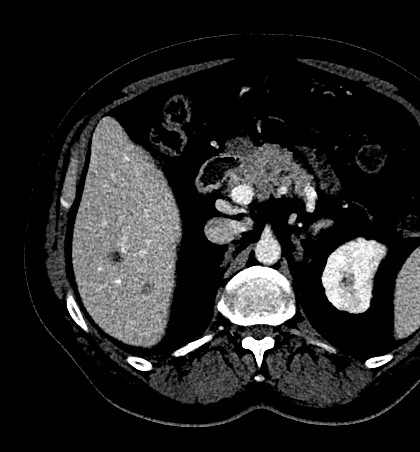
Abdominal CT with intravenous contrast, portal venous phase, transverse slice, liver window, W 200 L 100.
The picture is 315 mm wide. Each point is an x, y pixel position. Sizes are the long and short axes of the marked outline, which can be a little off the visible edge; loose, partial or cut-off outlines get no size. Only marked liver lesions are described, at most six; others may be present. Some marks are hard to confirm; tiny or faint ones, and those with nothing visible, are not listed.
- Findings: This slice shows two marked liver lesions. (1) Poorly enhancing, hypoattenuating focal lesion, 12 x 10 mm, in the right liver lobe, at (115, 257). (2) 9 x 7 mm hypoattenuating lesion in the right lobe, at (147, 288).
- Appearance: Lesion 1 is hypoattenuating to the liver parenchyma by about 70 HU (45 versus 115 HU). Its margin is well defined.
- Impression: Multiple liver lesions in the right lobe, up to 1.2 cm here.